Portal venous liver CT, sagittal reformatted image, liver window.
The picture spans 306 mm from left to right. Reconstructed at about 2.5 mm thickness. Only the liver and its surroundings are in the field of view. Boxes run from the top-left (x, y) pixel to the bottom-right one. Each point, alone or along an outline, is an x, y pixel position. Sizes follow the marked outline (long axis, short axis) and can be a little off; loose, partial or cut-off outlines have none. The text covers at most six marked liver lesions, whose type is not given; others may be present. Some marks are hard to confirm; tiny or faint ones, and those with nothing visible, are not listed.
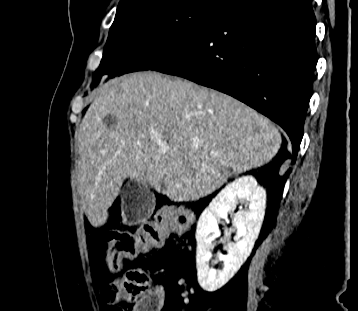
FINDINGS: At least two marked liver lesions are seen on this plane. (1) Round hypoattenuating focal lesion, 1.4 x 1.2 cm, in the liver, within (103, 113) to (116, 129). (2) Hypoattenuating lesion in the right liver lobe, toward the back, at (229, 170). This plane passes near its edge. Lesion 1's attenuation is about 35 HU; the adjacent liver is about 80 HU.
Conclusion: Multiple liver lesions, up to 1.4 cm here.